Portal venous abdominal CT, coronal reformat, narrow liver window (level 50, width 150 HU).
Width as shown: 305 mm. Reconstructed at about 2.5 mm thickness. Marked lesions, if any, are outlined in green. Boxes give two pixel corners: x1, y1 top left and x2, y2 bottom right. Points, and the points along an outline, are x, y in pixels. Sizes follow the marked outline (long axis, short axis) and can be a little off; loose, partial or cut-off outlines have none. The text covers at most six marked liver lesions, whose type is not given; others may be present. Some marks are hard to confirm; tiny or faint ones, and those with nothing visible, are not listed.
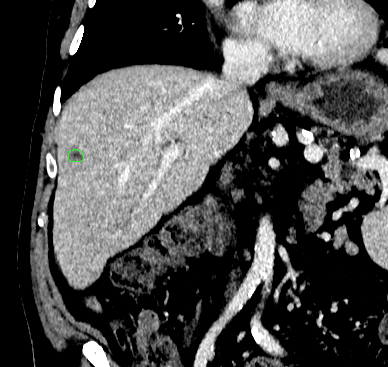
- Findings: A hypoattenuating lesion is seen in the right liver lobe; it measures about 11 by 9 mm on this plane.
- Appearance: It measures about 30 HU against about 70 HU in the liver around it.
- Impression: Hypoattenuating lesion, 1.1 cm, in the right liver lobe.